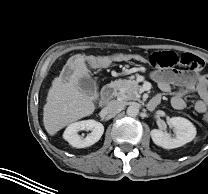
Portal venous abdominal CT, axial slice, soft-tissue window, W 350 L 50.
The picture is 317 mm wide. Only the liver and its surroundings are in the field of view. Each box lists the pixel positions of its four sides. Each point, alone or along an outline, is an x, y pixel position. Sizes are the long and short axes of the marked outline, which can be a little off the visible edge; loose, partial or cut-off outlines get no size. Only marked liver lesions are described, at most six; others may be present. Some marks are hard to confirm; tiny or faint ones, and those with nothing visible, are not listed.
- Findings: Two focal liver lesions are marked on this slice. (1) Oval hypoattenuating, poorly enhancing lesion, 29 x 17 mm, in the right hepatic lobe, outline (66, 66) (70, 66) (73, 69) (73, 73) (69, 81) (68, 82) (63, 83) (61, 81) (61, 74) (62, 73) (63, 69). (2) Oval hypoattenuating lesion, in the liver, at (73, 59). This slice passes near its lower end.
- Appearance: Lesion 1 measures about 55 HU against about 95 HU in the liver around it.
- Impression: Multiple liver lesions, up to 2.9 cm here.